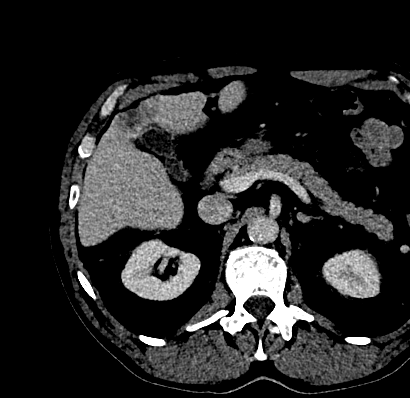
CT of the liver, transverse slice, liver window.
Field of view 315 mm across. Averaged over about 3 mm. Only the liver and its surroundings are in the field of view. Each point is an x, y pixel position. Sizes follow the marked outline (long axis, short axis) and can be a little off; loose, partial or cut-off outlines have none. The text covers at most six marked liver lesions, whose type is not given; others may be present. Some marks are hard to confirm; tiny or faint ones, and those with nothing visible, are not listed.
Findings: A hypoattenuating lesion is seen mainly in the right lobe. It measures about 50 HU against about 75 HU in the liver around it. Position: (132, 120).
Conclusion: Hypoattenuating lesion mainly in the right lobe.